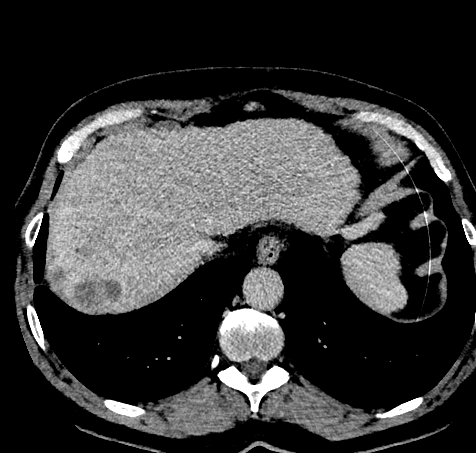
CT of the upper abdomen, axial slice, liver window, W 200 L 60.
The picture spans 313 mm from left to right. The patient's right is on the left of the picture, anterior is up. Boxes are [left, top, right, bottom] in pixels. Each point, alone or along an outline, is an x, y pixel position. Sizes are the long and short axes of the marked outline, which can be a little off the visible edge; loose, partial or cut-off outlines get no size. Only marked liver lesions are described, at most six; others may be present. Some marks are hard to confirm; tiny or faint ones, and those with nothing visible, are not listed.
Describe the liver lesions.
One marked liver lesion appears as at least two separate parts on this slice. (1a) 32 by 19 mm ovoid hypoattenuating part in the right lobe, toward the back, within [73, 280, 120, 308]. (1b) Hypoattenuating part, 10 by 8 mm, in the right lobe, within [51, 270, 65, 283].
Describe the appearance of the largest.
Part 1a's attenuation is about 55 HU; the adjacent liver is about 90 HU.